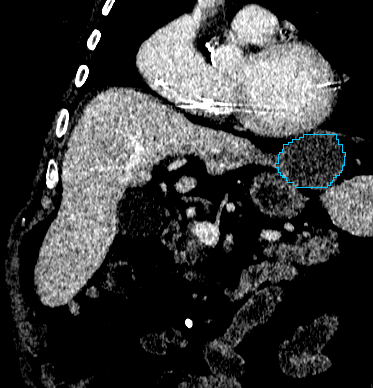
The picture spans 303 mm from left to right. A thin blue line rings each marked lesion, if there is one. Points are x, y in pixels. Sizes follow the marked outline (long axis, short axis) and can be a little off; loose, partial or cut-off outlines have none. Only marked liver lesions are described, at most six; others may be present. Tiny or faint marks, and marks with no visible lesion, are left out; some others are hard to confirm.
Portal venous liver CT, coronal reformatted image, narrow liver window (level 100, width 160 HU).
This plane shows an ovoid poorly enhancing, hypoattenuating mass in the left liver lobe, about 56 by 43 mm. Its attenuation is about 45 HU; the adjacent liver is about 120 HU.